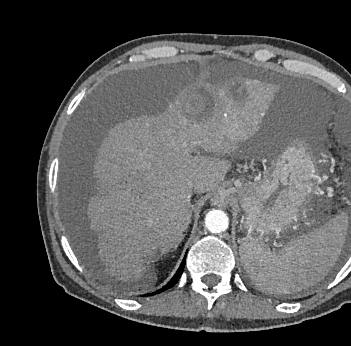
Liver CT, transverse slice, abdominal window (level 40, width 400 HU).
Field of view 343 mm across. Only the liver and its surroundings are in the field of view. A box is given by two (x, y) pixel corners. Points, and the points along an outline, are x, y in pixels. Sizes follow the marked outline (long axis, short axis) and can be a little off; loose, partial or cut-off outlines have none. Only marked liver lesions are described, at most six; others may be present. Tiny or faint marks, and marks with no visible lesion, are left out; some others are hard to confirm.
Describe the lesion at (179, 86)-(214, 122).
Hypoattenuating lesion in the left hepatic lobe, about 37 x 36 mm. Its attenuation is about 30 HU; the adjacent liver is about 55 HU.
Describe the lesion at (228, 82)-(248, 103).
Round hypoattenuating lesion in the left hepatic lobe, about 22 x 19 mm. It measures about 25 HU against about 65 HU in the liver around it.